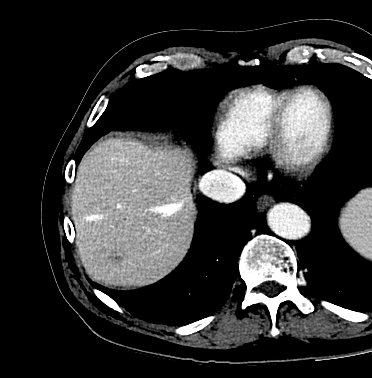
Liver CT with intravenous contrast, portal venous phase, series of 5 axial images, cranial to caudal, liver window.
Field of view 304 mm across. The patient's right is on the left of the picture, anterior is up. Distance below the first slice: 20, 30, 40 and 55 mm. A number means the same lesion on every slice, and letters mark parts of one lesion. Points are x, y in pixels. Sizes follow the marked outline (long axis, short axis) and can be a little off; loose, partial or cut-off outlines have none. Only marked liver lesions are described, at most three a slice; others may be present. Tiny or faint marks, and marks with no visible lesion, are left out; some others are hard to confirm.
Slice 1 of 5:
(1) There is a round hypoattenuating lesion in the right liver lobe, toward the back, measuring about 11 x 10 mm. Its attenuation is about 90 HU; the adjacent liver is about 110 HU. It lies at (115, 257).
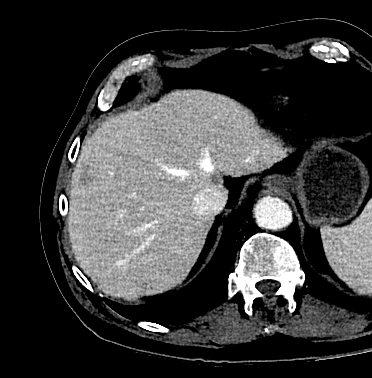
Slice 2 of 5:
(2) A hypoattenuating focal lesion is seen in the right hepatic lobe. This slice passes near its upper end. It is hypoattenuating to the liver parenchyma by about 25 HU (90 versus 115 HU). It lies at (86, 177).
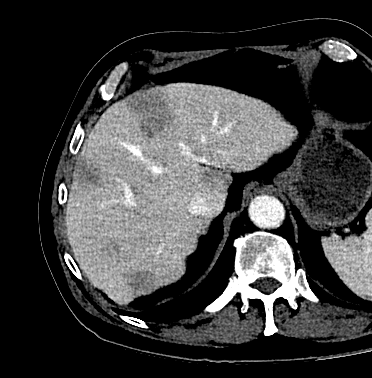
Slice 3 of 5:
Three marked liver lesions are seen on this slice. (3) 41 x 36 mm hypoattenuating mass lesion mainly in the right lobe, at (155, 110). (2) Hypoattenuating lesion, 27 x 23 mm, in the right hepatic lobe, at (88, 175). (4) Hypoattenuating focal lesion in the right lobe, posteriorly, at (137, 279). Lesion 3 is hypoattenuating to the liver parenchyma by about 30 HU (85 versus 115 HU).
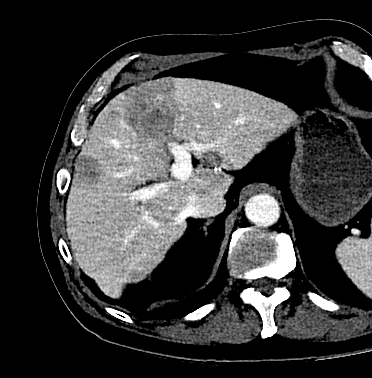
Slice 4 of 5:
At least four marked liver lesions are seen on this slice. (3) 51 x 45 mm hypoattenuating lesion in the liver, at (150, 108). (2) 26 x 23 mm rounded hypoattenuating lesion in the right hepatic lobe, at (88, 171). (5) 14 x 11 mm oval hypoattenuating lesion in the liver, at (211, 158). Lesion 3 measures about 90 HU against about 115 HU in the liver around it.
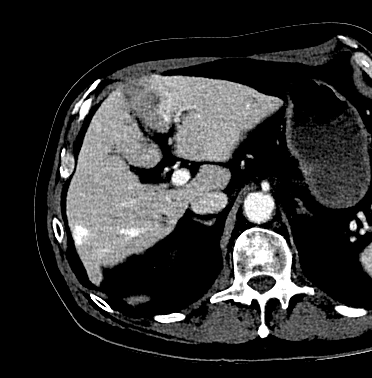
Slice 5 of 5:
Three focal liver lesions are marked on this slice. (3) Hypoattenuating lesion, 44 x 24 mm, mostly in the right hepatic lobe, at (145, 102). (6) Ovoid hyperattenuating lesion, 13 x 7 mm, in the right lobe, at (79, 233). (7) Round hypoattenuating focal lesion, 11 x 9 mm, in the right liver lobe, at (163, 220). Lesion 3 is hypoattenuating to the liver parenchyma by about 25 HU (90 versus 115 HU).
Conclusion: Seven marked liver lesions are seen on these slices. The largest spans 46 mm transverse, 54 mm anteroposterior and 42 mm craniocaudal, volume about 42 mL.